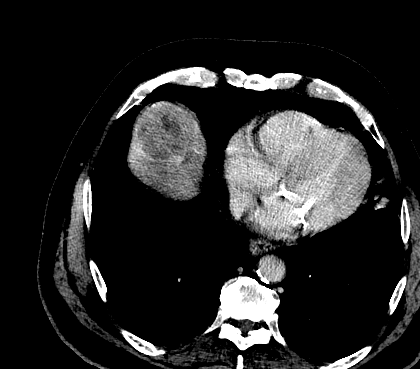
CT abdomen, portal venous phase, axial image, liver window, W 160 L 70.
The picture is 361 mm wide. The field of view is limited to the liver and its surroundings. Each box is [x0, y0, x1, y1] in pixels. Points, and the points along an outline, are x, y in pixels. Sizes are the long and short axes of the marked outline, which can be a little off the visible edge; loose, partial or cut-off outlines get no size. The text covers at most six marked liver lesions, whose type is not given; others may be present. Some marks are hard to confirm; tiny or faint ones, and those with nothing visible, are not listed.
- Findings: Mass with heterogeneous enhancement in the liver, about 54 x 46 mm.
- Position: Its outline runs through 165,107 172,107 183,117 189,118 193,121 195,141 192,147 193,156 191,158 187,158 183,154 177,154 165,159 158,159 150,156 142,149 142,144 138,136 138,128 140,123 155,111.
- Impression: Mass with heterogeneous enhancement, 5.4 cm, in the liver.